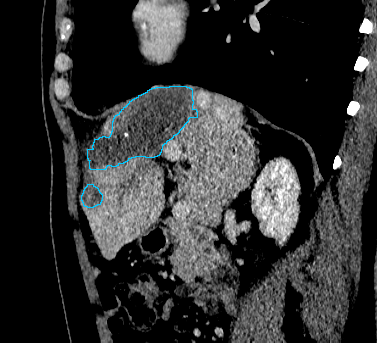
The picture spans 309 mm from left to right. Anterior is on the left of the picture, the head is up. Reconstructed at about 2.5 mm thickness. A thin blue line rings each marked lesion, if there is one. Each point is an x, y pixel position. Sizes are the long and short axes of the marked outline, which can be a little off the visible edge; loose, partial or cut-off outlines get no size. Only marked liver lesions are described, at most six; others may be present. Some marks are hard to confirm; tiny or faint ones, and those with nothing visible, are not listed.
CT of the upper abdomen with intravenous contrast, portal venous phase, sagittal reformatted image, liver window, W 200 L 90.
This plane shows two marked areas that join into one lesion outside it. (1a) Hypoattenuating, poorly enhancing part, 104 x 47 mm, in the liver, at (141, 129). (1b) Round hypoattenuating part, 18 x 16 mm, in the liver, at (91, 197). Part 1a is hypoattenuating to the liver parenchyma by about 45 HU (50 versus 95 HU).